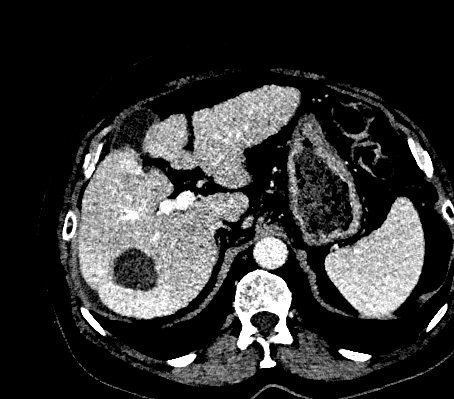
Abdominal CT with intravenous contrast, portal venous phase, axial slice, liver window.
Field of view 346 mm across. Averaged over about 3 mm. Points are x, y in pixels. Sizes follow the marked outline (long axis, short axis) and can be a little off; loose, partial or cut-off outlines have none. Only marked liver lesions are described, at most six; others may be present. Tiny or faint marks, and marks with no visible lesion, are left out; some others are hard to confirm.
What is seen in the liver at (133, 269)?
Round hypoattenuating lesion in the right lobe, toward the back, about 37 by 31 mm. It measures about 30 HU against about 115 HU in the liver around it. It is well defined.
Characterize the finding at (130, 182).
Hypoattenuating lesion in the right lobe. It is larger on the slices above. Its attenuation is about 95 HU; the adjacent liver is about 115 HU.